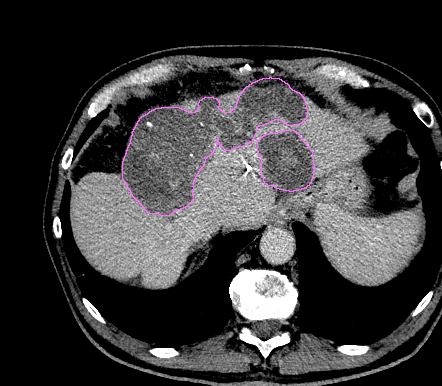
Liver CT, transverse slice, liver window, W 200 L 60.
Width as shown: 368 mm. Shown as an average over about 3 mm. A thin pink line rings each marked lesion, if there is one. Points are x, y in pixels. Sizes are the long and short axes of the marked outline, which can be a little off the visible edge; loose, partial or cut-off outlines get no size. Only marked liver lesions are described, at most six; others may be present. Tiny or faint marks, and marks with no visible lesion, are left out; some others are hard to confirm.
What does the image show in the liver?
One marked liver lesion appears as two separate parts on this slice. (1a) Hypoattenuating part in the liver, 164 by 82 mm overall, at (168, 146). (1b) 55 by 46 mm hypoattenuating part in the left liver lobe, at (287, 163).
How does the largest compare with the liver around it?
Part 1a is hypoattenuating to the liver parenchyma by about 40 HU (40 versus 80 HU). Its outline is notched, as when neighboring lesions touch.